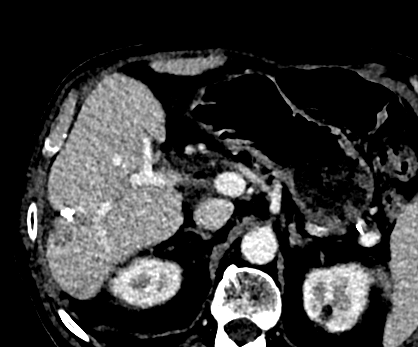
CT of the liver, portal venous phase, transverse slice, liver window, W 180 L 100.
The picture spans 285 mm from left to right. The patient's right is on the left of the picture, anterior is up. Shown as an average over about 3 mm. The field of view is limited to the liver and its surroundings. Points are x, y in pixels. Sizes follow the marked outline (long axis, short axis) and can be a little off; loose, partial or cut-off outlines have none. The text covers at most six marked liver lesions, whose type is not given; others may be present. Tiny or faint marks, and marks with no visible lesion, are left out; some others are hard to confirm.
On this image: A hypoattenuating lesion is seen in the right liver lobe, toward the back. It lies at (64, 239).
Conclusion: Hypoattenuating lesion in the right liver lobe.